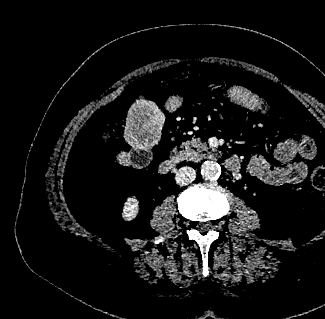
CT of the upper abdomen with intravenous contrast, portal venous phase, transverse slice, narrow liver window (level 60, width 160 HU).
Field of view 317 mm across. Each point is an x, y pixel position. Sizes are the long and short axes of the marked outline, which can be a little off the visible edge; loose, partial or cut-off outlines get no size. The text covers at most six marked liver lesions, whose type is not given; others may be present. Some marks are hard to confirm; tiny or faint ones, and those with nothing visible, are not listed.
- Findings: Lesion in the liver, subcapsular.
- Position: It lies at (143, 124).
- Impression: Lesion in the liver.